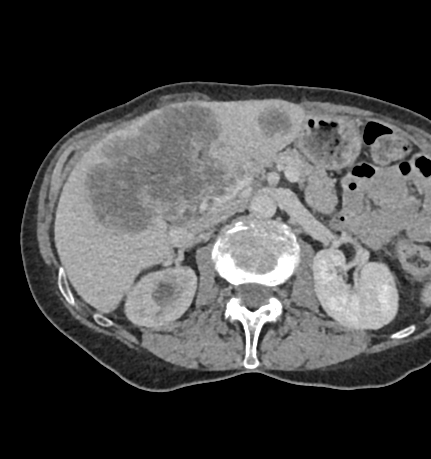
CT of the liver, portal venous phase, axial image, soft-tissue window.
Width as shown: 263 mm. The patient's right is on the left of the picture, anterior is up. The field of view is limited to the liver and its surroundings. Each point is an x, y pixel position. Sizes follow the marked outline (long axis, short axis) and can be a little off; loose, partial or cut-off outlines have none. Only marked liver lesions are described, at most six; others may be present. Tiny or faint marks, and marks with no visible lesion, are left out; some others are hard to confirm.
On this image: Two marked liver lesions are seen on this slice. (1) 97 x 69 mm hypoattenuating lesion mainly in the right lobe, at (166, 168). (2) Poorly enhancing, hypoattenuating lesion, 21 x 20 mm, in the left liver lobe, at (275, 121). Lesion 1 measures about 35 HU against about 100 HU in the liver around it. It enhances only in part, measuring from about 15 to 70 HU.
IMPRESSION: Multiple liver lesions in both lobes, up to 9.7 cm here.